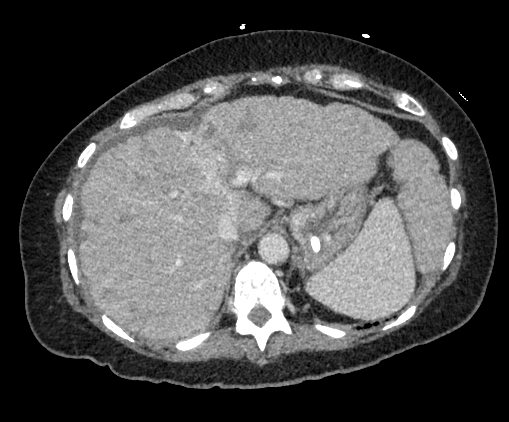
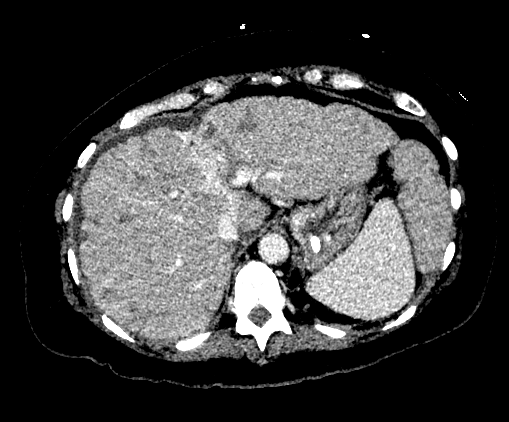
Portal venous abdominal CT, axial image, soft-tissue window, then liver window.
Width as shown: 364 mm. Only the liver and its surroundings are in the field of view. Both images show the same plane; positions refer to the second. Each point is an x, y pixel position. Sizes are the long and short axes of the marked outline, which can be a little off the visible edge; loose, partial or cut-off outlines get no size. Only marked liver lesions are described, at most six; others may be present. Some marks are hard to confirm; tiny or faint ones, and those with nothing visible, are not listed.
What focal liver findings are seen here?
Four marked liver lesions are seen on this slice. (1) Hypoattenuating lesion, in the left lobe, at (244, 126). (2) 0.6 cm hypoattenuating lesion in the liver, at (210, 131). (3) Hypoattenuating lesion, in the right hepatic lobe, posteriorly, at (106, 294). It is larger on the slices below. (4) 0.6 cm hypoattenuating lesion in the right lobe, at (123, 219). At this size, lesions 2 and 4 are too small to characterize.